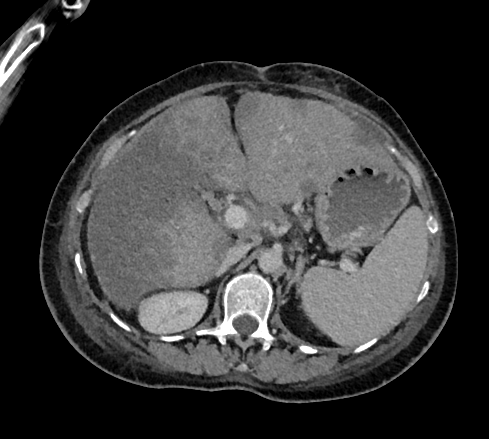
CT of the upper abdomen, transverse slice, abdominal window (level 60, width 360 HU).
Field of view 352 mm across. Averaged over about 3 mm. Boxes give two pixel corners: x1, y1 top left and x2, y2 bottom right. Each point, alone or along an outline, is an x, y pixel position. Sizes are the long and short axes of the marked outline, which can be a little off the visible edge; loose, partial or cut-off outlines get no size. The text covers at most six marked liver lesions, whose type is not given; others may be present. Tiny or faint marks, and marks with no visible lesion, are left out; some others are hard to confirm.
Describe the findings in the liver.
This slice shows at least four marked liver lesions. (1) 13.0 x 6.5 cm hypoattenuating mass mostly in the right hepatic lobe, subcapsular, within x1=90 y1=127 x2=201 y2=303. (2) Hypoattenuating lesion in the left liver lobe, at (364, 137). (3) Hypoattenuating lesion, 1.2 x 1.1 cm, in the left hepatic lobe, within x1=300 y1=180 x2=315 y2=194. (4) Hypoattenuating focal lesion in the left liver lobe, at (250, 107).
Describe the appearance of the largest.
Lesion 1's attenuation is about 25 HU; the adjacent liver is about 55 HU.